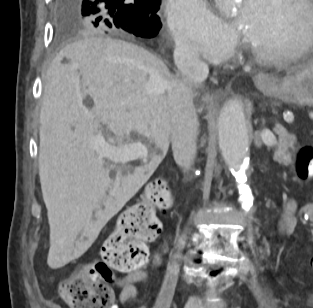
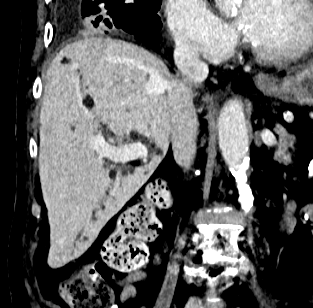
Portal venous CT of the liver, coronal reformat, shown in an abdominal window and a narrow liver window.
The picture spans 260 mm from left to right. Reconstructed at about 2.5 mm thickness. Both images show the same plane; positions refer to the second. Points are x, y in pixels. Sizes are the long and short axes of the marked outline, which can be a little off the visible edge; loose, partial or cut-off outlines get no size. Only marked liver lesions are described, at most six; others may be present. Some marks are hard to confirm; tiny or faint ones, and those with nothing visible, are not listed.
This plane shows at least three marked liver lesions. (1) Hypoattenuating focal lesion, 13 x 9 mm, in the right lobe, at (88, 102). (2) 8 x 6 mm hypoattenuating focal lesion in the right lobe, at (65, 60). (3) 4 mm hypoattenuating lesion in the right liver lobe, at (85, 237). Lesions 2 and 3 are too small to characterize. Lesion 1 is hypoattenuating to the liver parenchyma by about 95 HU (5 versus 100 HU). It is well circumscribed.